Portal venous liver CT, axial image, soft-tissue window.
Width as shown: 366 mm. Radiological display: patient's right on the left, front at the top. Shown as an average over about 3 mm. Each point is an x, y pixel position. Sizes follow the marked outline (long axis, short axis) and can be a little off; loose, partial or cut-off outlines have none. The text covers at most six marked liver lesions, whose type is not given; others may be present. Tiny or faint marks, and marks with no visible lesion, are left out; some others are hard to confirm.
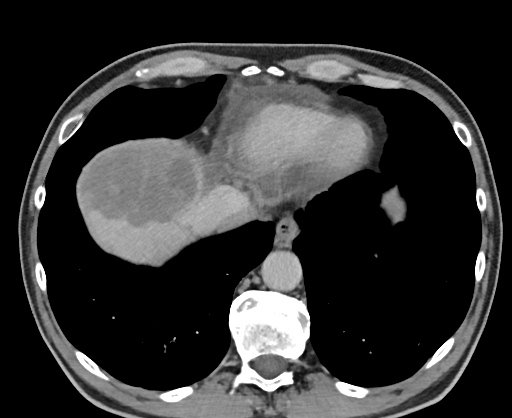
Poorly enhancing, hypoattenuating lesion mostly in the right hepatic lobe, abutting the liver capsule, about 83 by 60 mm. Its attenuation is about 55 HU; the adjacent liver is about 105 HU.